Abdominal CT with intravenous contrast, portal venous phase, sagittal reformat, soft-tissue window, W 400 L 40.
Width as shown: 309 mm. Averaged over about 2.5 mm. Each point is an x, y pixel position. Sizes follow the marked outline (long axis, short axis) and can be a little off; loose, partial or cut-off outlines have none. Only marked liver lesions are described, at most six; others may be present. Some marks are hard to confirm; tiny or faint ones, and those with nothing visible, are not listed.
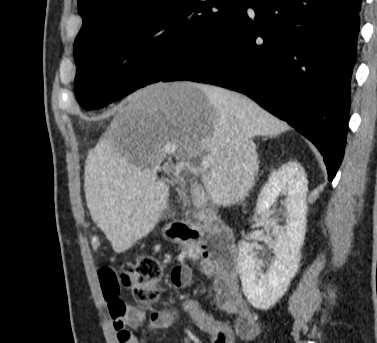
Hypoattenuating, poorly enhancing lesion mostly in the right hepatic lobe, subcapsular, about 9.0 x 6.2 cm. It measures about 50 HU against about 105 HU in the liver around it.